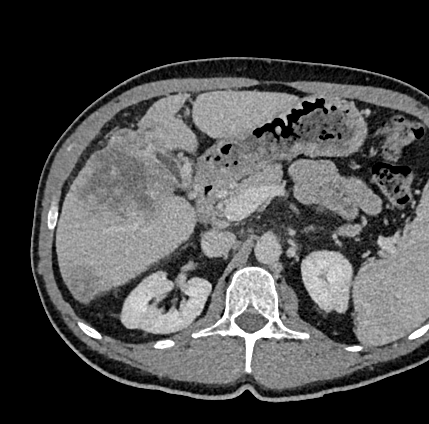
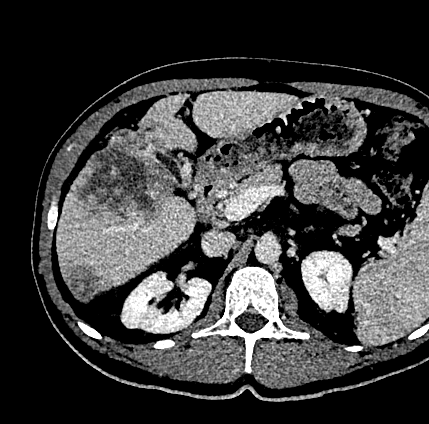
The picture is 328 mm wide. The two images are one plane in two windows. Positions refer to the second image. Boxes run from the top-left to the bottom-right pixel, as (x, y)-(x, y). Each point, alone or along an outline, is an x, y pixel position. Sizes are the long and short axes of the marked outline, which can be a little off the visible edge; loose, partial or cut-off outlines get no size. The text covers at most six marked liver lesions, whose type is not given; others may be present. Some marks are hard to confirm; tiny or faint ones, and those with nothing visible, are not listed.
Abdominal CT with intravenous contrast, portal venous phase, transverse slice, soft-tissue window, then liver window.
On this image: This slice shows two marked liver lesions. (1) 78 by 64 mm hypoattenuating lesion mostly in the right hepatic lobe, outline (119, 131) (141, 133) (147, 137) (156, 138) (164, 144) (163, 152) (154, 153) (150, 149) (147, 151) (173, 178) (174, 183) (169, 193) (158, 201) (157, 210) (151, 217) (146, 218) (139, 215) (124, 217) (106, 210) (91, 212) (76, 194) (76, 187) (92, 158) (107, 147). (2) Poorly enhancing, hypoattenuating lesion in the right lobe, posteriorly, subcapsular, at (82, 279). This slice passes near its lower end. Lesion 1's attenuation is about 50 HU; the adjacent liver is about 90 HU. It enhances only in part, measuring from about 20 to 85 HU.
Impression: Two liver lesions in the right lobe, the largest 7.8 cm on this slice.